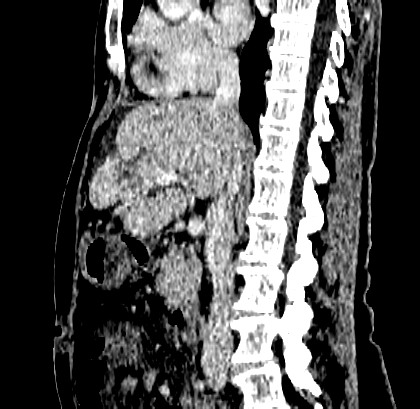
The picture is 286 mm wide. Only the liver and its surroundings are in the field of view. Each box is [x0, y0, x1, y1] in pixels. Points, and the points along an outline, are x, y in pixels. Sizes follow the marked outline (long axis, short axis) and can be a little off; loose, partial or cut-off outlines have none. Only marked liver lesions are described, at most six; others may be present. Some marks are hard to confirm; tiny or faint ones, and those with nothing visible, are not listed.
CT of the upper abdomen with intravenous contrast, portal venous phase, sagittal reformatted image, liver window, W 150 L 70.
FINDINGS: This plane shows a hypoattenuating focal lesion in the left liver lobe. It is hypoattenuating to the liver parenchyma by about 30 HU (65 versus 95 HU). It is partially enhancing, ranging from about 35 to 95 HU. Location on the image: (130, 172).
Impression: Hypoattenuating focal lesion in the left liver lobe.